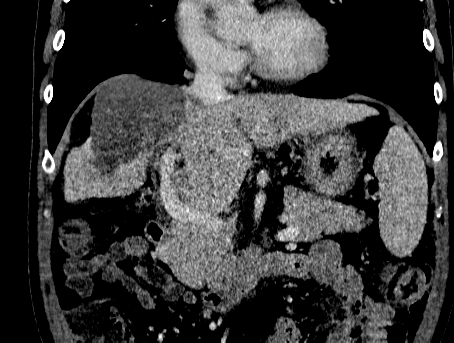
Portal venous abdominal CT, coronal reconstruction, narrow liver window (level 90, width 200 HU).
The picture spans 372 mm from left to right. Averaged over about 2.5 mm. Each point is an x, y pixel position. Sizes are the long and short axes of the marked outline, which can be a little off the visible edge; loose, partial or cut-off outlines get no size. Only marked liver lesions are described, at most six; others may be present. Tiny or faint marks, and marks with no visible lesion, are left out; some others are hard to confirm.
On this image: Two marked liver lesions are seen on this plane. (1) 100 x 69 mm ovoid hypoattenuating, poorly enhancing mass in the right lobe, at (142, 114). (2) Hypoattenuating focal lesion, in the left hepatic lobe, at (277, 122). Lesion 1 measures about 50 HU against about 95 HU in the liver around it.
Conclusion: Multiple liver lesions in both lobes, up to 10.0 cm here.